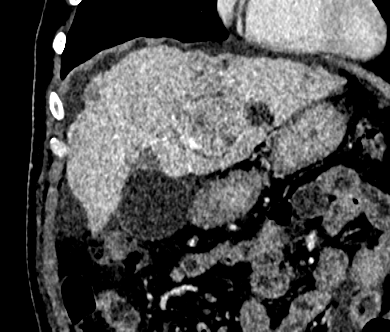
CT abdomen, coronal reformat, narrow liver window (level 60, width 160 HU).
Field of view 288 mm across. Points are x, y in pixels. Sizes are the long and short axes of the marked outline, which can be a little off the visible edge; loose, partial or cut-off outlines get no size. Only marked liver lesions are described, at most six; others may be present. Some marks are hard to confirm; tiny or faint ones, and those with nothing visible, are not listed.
Description: Four focal liver lesions are marked on this plane. (1) Large mildly hypoattenuating lesion in the left hepatic lobe, at (207, 112). (2) 22 by 18 mm rounded hypoattenuating focal lesion in the left hepatic lobe, at (259, 115). (3) Hypoattenuating lesion in the right hepatic lobe, at (94, 94). This plane passes near its edge. (4) Hypoattenuating lesion in the liver, at (147, 151). Lesion 1 is hypoattenuating to the liver parenchyma by about 15 HU (70 versus 85 HU). It could be a cluster of lesions or two adjacent lesions that have merged.
Conclusion: Multiple liver lesions in both lobes. All are hypoattenuating to the liver.